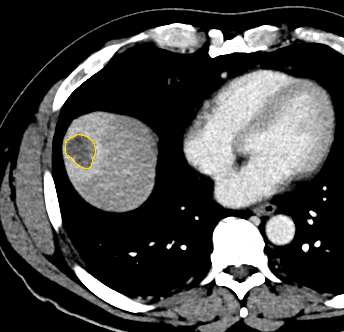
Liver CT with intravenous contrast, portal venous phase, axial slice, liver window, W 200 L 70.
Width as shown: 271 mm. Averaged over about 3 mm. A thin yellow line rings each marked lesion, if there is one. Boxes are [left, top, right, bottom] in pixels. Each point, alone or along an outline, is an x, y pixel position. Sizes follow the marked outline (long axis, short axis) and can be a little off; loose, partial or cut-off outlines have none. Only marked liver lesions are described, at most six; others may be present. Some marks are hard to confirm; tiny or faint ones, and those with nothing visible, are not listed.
Poorly enhancing, hypoattenuating lesion in the right lobe, about 2.7 x 2.3 cm. It is hypoattenuating to the liver parenchyma by about 55 HU (50 versus 105 HU). It is well defined.